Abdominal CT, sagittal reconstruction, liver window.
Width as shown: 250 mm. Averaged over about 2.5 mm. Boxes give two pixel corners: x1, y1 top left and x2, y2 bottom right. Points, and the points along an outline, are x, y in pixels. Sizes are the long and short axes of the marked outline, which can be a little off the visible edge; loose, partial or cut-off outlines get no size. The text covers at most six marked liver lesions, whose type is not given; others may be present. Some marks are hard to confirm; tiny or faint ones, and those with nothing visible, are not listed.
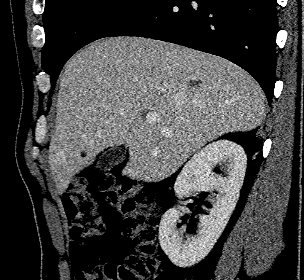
Description: Two marked liver lesions are seen on this plane. (1) 10 by 7 mm hypoattenuating lesion in the right lobe, outline 190,80 198,80 200,82 199,85 197,87 189,86 188,82. (2) 5 mm hypoattenuating lesion in the liver, within x1=81 y1=152 x2=86 y2=156. At this size, lesion 2 is too small to characterize. Lesion 1's attenuation is about 60 HU; the adjacent liver is about 110 HU.
Summary: Multiple liver lesions, up to 1.0 cm here.